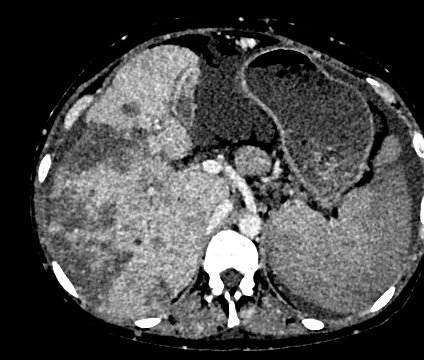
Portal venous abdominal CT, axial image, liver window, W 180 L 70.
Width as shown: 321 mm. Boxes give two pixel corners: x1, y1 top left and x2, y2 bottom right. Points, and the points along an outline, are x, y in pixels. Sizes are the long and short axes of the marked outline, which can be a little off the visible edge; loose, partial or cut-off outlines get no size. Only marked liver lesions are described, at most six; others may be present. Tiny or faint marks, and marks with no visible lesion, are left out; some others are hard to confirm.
- Findings: There are at least six marked areas on this slice; they are parts of at least three liver lesions. (1a) Large poorly enhancing, hypoattenuating part in the right lobe, at (71, 210). (1b) Large lobulated hypoattenuating part mainly in the right lobe, at (116, 148). (1c) Hypoattenuating, poorly enhancing part, in the right liver lobe, toward the back, at (161, 291). (1d) Hypoattenuating part in the right hepatic lobe, at (161, 186). (2) 5 mm hypoattenuating lesion in the right liver lobe, within x1=134 y1=238 x2=140 y2=244. (3) Hypoattenuating focal lesion in the right lobe, at (157, 241). Lesion 2 is too small to characterize.
- Appearance: Part 1a measures about 55 HU against about 90 HU in the liver around it. Its outline is notched, as when neighboring lesions touch.
- Impression: Multiple liver lesions in the right lobe. All are hypoattenuating to the liver.